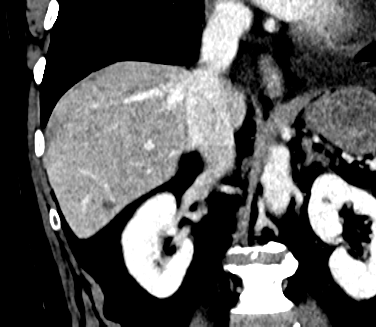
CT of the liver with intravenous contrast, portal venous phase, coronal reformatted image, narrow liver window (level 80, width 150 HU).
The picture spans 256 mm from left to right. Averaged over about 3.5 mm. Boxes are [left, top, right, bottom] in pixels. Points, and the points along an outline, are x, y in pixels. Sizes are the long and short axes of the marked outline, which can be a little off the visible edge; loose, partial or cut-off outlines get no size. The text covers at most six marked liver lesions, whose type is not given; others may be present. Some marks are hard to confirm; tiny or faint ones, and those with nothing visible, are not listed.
Round hypoattenuating lesion in the right lobe, about 1.0 x 0.8 cm. Its attenuation is about 60 HU; the adjacent liver is about 100 HU. It lies within [102, 200, 115, 211].